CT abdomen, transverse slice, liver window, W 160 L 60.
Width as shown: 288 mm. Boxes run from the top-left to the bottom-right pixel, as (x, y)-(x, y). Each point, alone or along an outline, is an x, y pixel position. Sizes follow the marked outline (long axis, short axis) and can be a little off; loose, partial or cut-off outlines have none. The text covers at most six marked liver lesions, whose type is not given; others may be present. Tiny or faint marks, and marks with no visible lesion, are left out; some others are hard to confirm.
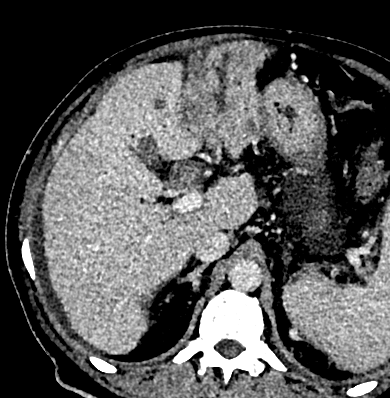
Three focal liver lesions are marked on this slice. (1) Large hypoattenuating lesion, in the left hepatic lobe, at (205, 108). (2) Rounded hypoattenuating lesion, 1.0 x 1.0 cm, in the left hepatic lobe, outline (158, 97) (164, 99) (165, 101) (165, 105) (161, 109) (157, 109) (154, 107) (154, 100). (3) Hypoattenuating lesion in the left hepatic lobe, at (251, 124). Lesion 1's attenuation is about 60 HU; the adjacent liver is about 80 HU. Its attenuation is heterogeneous, from about 20 to 85 HU. It may consist of adjoining lesions.